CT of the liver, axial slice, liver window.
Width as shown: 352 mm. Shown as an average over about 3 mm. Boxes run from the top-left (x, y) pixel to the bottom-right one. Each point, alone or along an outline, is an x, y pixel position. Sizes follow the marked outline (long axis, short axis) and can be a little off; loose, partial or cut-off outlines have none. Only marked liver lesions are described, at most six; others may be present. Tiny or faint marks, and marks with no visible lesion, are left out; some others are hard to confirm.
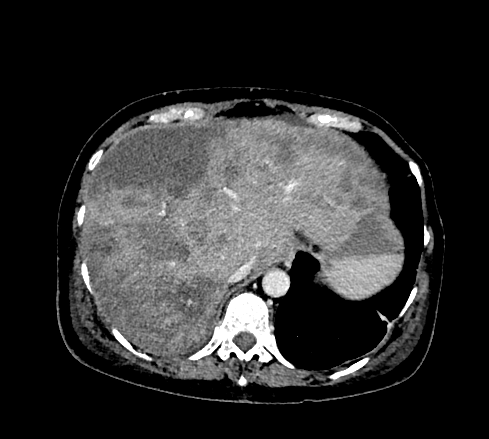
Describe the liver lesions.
There are six marked areas on this slice; they are parts of three liver lesions. (1a) Lobulated hypoattenuating part in the liver, 108 by 61 mm overall, within (90, 125) to (226, 205). (1b) Large hypoattenuating part, mainly in the right lobe, at (169, 316). (1c) Large hypoattenuating part mainly in the right lobe, at (159, 242). (2) Faintly hypoattenuating lesion, in the left lobe, at (355, 185). (3) Hypoattenuating lesion in the left hepatic lobe, at (285, 144). (1d) Hypoattenuating part, 15 by 12 mm, in the left liver lobe, within (224, 165) to (239, 184).
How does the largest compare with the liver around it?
Part 1a measures about 30 HU against about 60 HU in the liver around it. It could be a cluster of lesions or two adjacent lesions that have merged.